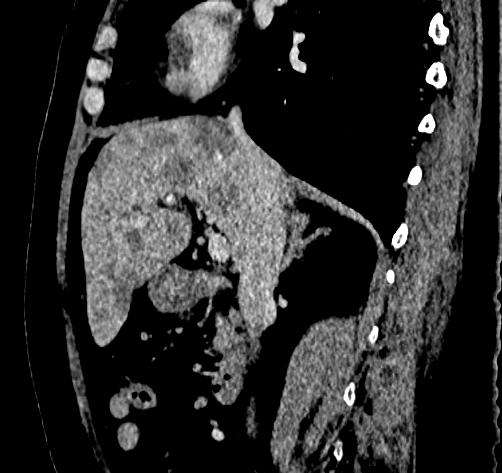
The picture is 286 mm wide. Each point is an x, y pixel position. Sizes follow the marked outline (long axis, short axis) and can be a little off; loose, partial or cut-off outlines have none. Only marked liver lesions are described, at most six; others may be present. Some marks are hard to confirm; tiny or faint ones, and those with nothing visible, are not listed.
CT of the upper abdomen with intravenous contrast, portal venous phase, sagittal reformat, liver window.
On this image: This plane shows at least five marked liver lesions. (1) Large hypoattenuating mass lesion, in the liver, at (208, 136). (2) Oval hypoattenuating lesion, 2.3 x 1.6 cm, mostly in the left hepatic lobe, abutting the liver capsule, at (122, 285). (3) 2.0 x 1.9 cm rounded hypoattenuating focal lesion in the liver, at (223, 197). (4) Hypoattenuating focal lesion, in the left hepatic lobe, abutting the liver capsule, at (106, 160). This plane passes near its edge. (5) 1.5 x 0.8 cm hypoattenuating, poorly enhancing focal lesion in the left hepatic lobe, at (133, 239). Lesion 1 is hypoattenuating to the liver parenchyma by about 20 HU (60 versus 80 HU). It could be a cluster of lesions or two adjacent lesions that have merged.
Conclusion: Multiple liver lesions. All are hypoattenuating to the liver.